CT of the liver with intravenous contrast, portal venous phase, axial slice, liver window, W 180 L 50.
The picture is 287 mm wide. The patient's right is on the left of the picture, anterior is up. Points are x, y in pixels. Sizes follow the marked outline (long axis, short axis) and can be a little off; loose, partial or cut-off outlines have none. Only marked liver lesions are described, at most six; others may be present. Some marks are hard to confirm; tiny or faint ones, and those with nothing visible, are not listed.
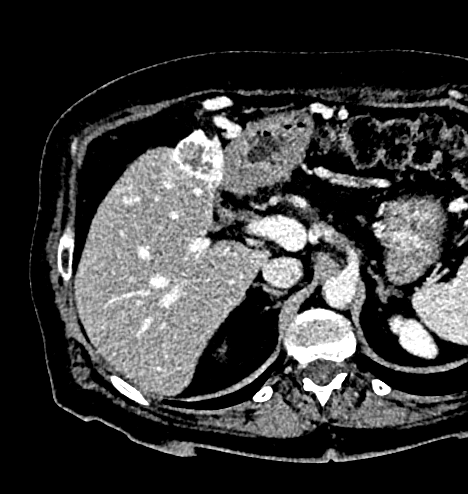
FINDINGS: Ovoid heterogeneous lesion in the liver, abutting the liver capsule, about 31 by 23 mm.
Summary: Ovoid heterogeneous lesion in the liver, up to 3.1 cm here.